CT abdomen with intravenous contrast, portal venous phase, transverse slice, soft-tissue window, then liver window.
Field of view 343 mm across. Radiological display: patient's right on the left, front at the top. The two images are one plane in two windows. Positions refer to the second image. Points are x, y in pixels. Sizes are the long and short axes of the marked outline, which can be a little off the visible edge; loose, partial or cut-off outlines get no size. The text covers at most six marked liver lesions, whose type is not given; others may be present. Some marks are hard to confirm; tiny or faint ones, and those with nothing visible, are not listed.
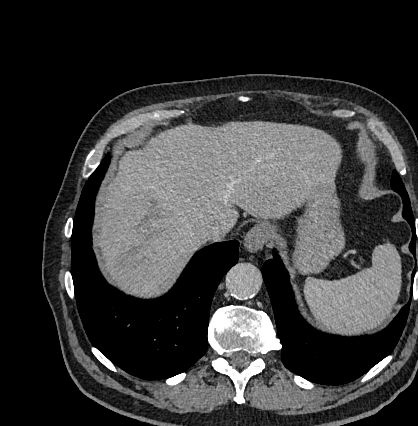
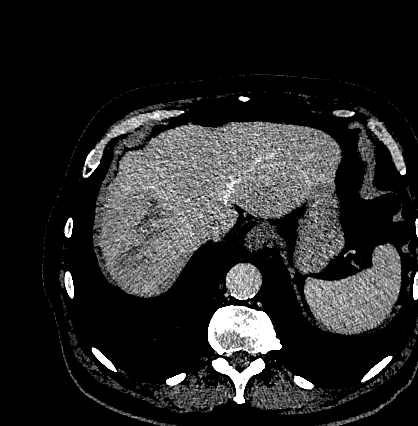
Findings: Large nearly isoattenuating mass lesion mostly in the right hepatic lobe. It measures about 75 HU against about 80 HU in the liver around it. Position: (139, 242).
IMPRESSION: Large nearly isoattenuating mass lesion mostly in the right hepatic lobe.